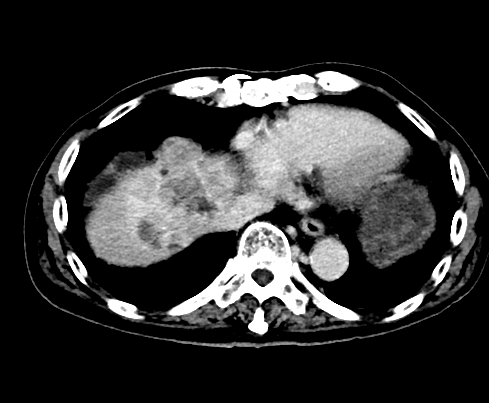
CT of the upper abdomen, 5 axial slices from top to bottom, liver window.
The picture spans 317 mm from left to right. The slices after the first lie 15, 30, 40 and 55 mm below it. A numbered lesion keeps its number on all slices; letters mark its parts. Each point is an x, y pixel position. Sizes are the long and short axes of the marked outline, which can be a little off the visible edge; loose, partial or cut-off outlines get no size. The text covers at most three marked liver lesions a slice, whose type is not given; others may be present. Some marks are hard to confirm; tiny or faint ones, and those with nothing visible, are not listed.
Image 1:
One marked liver lesion appears as two separate parts on this slice. (1a) 5.4 x 4.7 cm heterogeneous part mostly in the right hepatic lobe, at (192, 182). (1b) Ovoid hypoattenuating part, 1.8 x 1.0 cm, in the right hepatic lobe, at (147, 232). Part 1a's attenuation is heterogeneous, from about 50 to 105 HU.
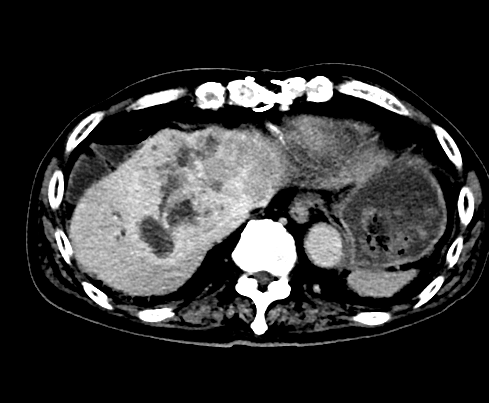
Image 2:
(1) This slice shows a large hypoattenuating lesion mostly in the right hepatic lobe. Its attenuation is about 80 HU; the adjacent liver is about 105 HU. It is heterogeneous, ranging from about 30 to 105 HU. It lies at (189, 172).
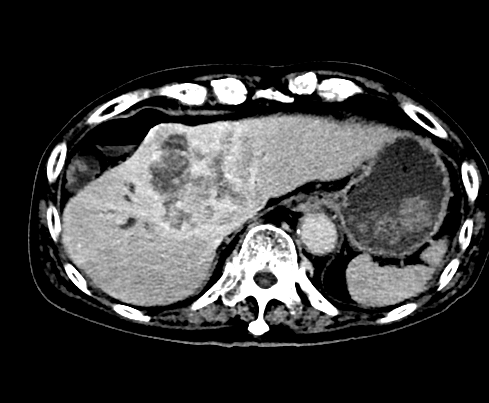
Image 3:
(1) Large hypoattenuating mass mostly in the right hepatic lobe. It measures about 85 HU against about 110 HU in the liver around it. It is heterogeneous, ranging from about 45 to 115 HU. It lies at (188, 180).
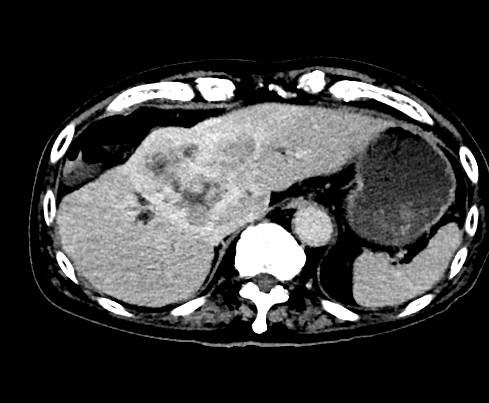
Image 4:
(1) A large hypoattenuating mass is seen in the liver. Its attenuation is about 85 HU; the adjacent liver is about 110 HU. It is heterogeneous, ranging from about 50 to 110 HU. It lies at (196, 194).
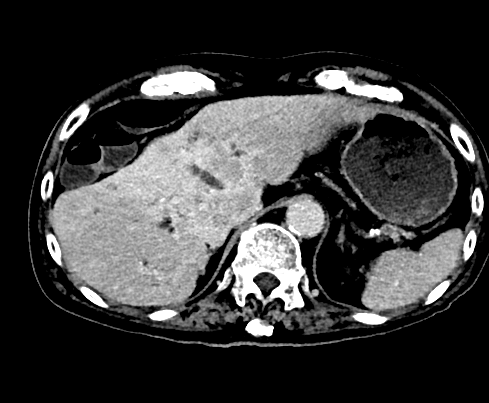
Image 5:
(1) This slice shows a lesion in the liver. It is larger on the slices above. Position: (225, 167).
Summary: Marked liver lesions in the right lobe; areas that are separate on one slice join above or below it.